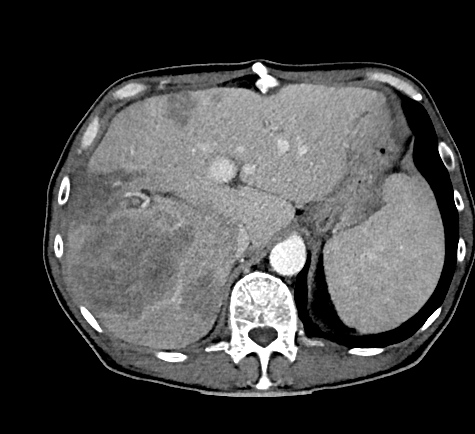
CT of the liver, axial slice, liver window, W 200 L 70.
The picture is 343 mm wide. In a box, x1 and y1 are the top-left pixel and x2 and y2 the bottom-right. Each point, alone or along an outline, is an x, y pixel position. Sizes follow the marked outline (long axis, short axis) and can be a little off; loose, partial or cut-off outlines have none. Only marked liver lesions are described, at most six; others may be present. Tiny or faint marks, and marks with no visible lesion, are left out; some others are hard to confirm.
Description: This slice shows at least four marked areas, which belong to at least two liver lesions. (1a) Faintly hypoattenuating part, 10.6 x 9.3 cm overall, mostly in the right hepatic lobe, within x1=72 y1=174 x2=195 y2=316. (1b) Round faintly hypoattenuating part, 3.3 x 3.0 cm, mostly in the right hepatic lobe, within x1=182 y1=272 x2=222 y2=317. (2) 2.5 x 2.1 cm rounded hypoattenuating lesion in the liver, within x1=165 y1=91 x2=195 y2=125. (1c) Mildly hypoattenuating part, in the liver, at (223, 233). Part 1a's attenuation is about 60 HU; the adjacent liver is about 75 HU. It could be a cluster of lesions or two adjacent lesions that have merged.
Impression: Multiple liver lesions, up to 10.6 cm here. All are hypoattenuating to the liver.